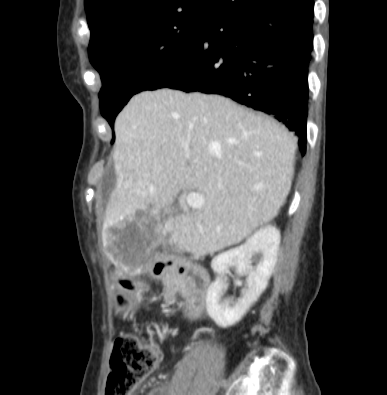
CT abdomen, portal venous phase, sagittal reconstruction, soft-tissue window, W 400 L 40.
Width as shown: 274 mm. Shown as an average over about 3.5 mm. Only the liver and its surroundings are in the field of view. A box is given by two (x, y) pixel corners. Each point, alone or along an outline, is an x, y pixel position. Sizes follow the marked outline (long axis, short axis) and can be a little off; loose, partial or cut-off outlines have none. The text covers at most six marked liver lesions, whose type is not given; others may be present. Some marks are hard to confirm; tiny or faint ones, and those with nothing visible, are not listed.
On this image: There is a hypoattenuating lesion mainly in the right lobe, measuring about 50 by 36 mm. Its attenuation is about 55 HU; the adjacent liver is about 130 HU. It enhances only in part, measuring from about 30 to 90 HU. Location on the image: (107, 204)-(162, 269).
IMPRESSION: Hypoattenuating lesion mainly in the right lobe, up to 5.0 cm here.